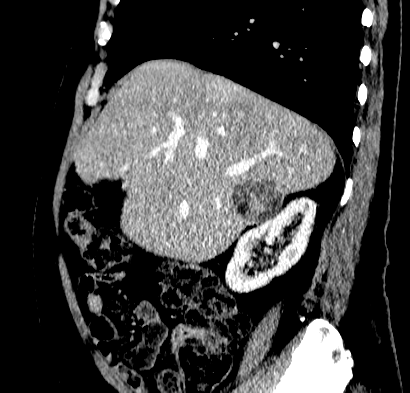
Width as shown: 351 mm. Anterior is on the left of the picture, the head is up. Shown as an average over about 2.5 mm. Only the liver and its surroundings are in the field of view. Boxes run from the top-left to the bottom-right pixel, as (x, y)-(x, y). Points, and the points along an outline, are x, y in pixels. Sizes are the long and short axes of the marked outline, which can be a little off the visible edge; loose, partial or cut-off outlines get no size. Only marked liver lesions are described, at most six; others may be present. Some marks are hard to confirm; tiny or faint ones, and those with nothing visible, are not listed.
CT abdomen, sagittal reformatted image, liver window, W 150 L 50.
There is a round hypoattenuating lesion in the right hepatic lobe, measuring about 43 x 39 mm. It measures about 35 HU against about 70 HU in the liver around it. Its attenuation is heterogeneous, from about 5 to 65 HU. Outline: (248, 179) (267, 180) (273, 182) (275, 191) (280, 198) (280, 205) (278, 211) (272, 218) (264, 221) (250, 221) (244, 218) (237, 211) (232, 199) (234, 188) (235, 186) (241, 184) (242, 182).